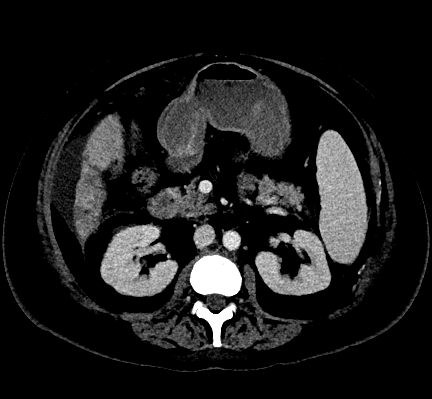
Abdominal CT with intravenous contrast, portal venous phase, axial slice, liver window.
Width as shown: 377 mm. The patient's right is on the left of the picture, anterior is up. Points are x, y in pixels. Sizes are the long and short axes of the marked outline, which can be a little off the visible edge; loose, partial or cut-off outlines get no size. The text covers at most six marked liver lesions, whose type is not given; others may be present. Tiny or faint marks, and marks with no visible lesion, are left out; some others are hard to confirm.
This slice shows two marked areas that join into one lesion outside it. (1a) Lobulated faintly hypoattenuating part, in the right hepatic lobe, at (90, 183). This slice passes near its lower end. (1b) Faintly hypoattenuating part in the right lobe, at (84, 216). This slice passes near its lower end. Part 1a measures about 55 HU against about 65 HU in the liver around it. It could be a cluster of lesions or two adjacent lesions that have merged.